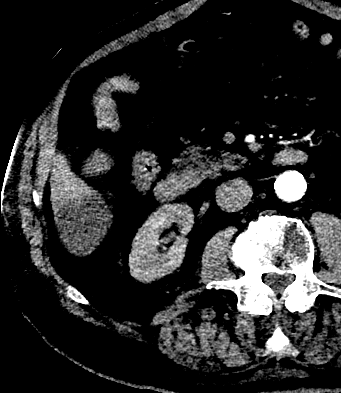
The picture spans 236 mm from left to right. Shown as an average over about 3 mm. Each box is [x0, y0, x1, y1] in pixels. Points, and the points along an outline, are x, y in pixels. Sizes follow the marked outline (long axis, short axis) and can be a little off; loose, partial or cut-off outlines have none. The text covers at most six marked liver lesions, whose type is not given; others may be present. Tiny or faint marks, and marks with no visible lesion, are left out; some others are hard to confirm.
Abdominal CT, axial slice, liver window.
- Findings: There is a hypoattenuating focal lesion in the right hepatic lobe, measuring about 4.2 x 3.7 cm.
- Appearance: It is hypoattenuating to the liver parenchyma by about 35 HU (15 versus 50 HU).
- Position: [57, 198, 110, 254].
- Impression: Hypoattenuating focal lesion in the right hepatic lobe, up to 4.2 cm here.